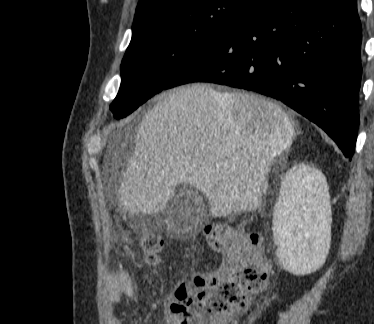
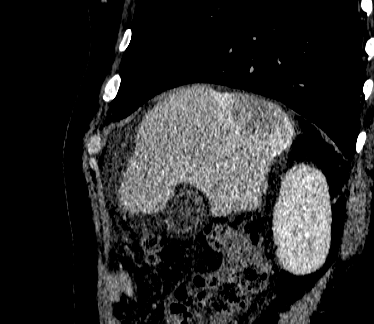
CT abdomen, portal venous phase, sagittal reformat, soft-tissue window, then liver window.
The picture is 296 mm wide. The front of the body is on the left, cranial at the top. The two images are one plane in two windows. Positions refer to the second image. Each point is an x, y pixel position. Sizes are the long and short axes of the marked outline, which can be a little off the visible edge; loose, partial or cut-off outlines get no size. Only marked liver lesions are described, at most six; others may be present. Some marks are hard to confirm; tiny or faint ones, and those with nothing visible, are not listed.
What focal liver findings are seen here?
This plane shows a large hypoattenuating mass lesion in the right liver lobe.
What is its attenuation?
Its attenuation is about 70 HU; the adjacent liver is about 95 HU.
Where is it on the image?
Position: (255, 119).